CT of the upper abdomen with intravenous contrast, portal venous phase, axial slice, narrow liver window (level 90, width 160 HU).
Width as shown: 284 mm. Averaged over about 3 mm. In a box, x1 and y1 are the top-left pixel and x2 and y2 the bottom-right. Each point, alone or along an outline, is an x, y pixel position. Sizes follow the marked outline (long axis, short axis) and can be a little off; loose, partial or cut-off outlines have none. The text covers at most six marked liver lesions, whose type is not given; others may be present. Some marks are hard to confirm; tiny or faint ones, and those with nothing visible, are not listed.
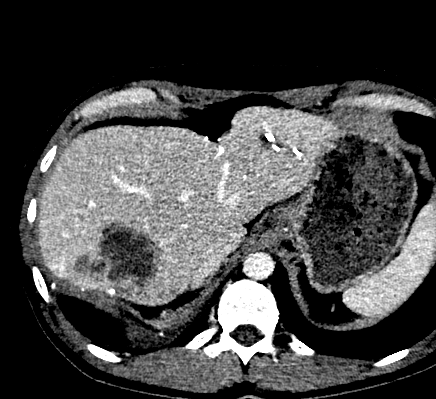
Description: A hypoattenuating mass is seen in the right hepatic lobe, posteriorly; it measures about 56 by 41 mm on this slice. It is hypoattenuating to the liver parenchyma by about 60 HU (50 versus 110 HU). It is partially enhancing, ranging from about 30 to 90 HU. Its bounding box is x1=75 y1=224 x2=158 y2=287.
Impression: Hypoattenuating mass in the right hepatic lobe, up to 5.6 cm here.